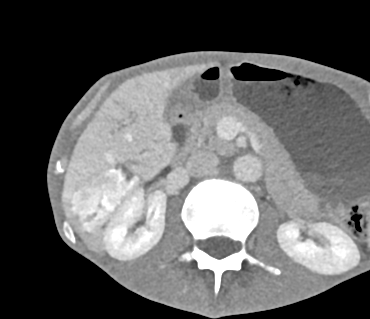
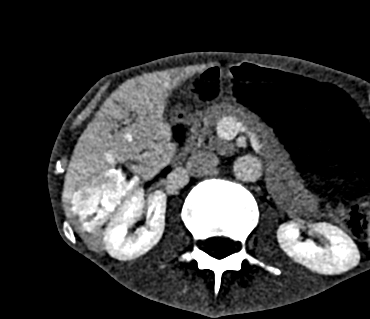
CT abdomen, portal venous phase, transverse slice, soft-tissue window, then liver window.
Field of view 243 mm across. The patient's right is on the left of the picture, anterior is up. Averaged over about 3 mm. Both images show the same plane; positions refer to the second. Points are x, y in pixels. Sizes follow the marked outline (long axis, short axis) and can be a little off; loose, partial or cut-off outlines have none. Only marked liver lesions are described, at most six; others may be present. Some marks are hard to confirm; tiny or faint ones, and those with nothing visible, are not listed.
This slice shows a hyperattenuating lesion in the right lobe, about 49 by 28 mm. It is hyperattenuating to the liver parenchyma by about 45 HU (175 versus 130 HU). It enhances unevenly, from about 130 to 210 HU.